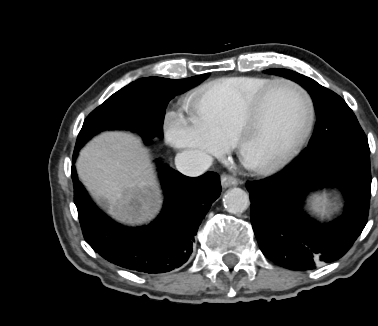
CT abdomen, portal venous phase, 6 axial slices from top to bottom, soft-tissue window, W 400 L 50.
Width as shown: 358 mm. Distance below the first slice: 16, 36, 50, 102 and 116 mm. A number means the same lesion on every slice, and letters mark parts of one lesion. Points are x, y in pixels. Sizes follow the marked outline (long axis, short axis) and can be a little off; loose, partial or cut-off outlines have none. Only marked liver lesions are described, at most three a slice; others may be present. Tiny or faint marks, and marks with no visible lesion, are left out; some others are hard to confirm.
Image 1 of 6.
(1) There is an oval hypoattenuating mass lesion in the right liver lobe. This slice passes near its upper end. It is hypoattenuating to the liver parenchyma by about 45 HU (60 versus 105 HU). It lies at (135, 203).
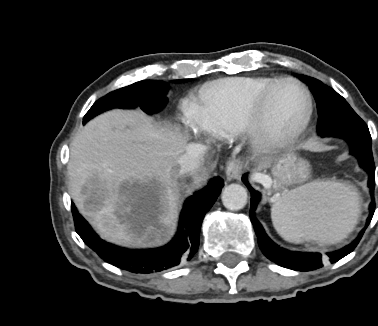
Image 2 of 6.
There are three marked areas on this slice; they are parts of two liver lesions. (1a) 67 x 59 mm rounded hypoattenuating, poorly enhancing part in the right lobe, at (140, 206). (1b) Hypoattenuating part, 38 x 29 mm, in the right lobe, at (93, 195). (2) 9 x 7 mm hypoattenuating lesion in the liver, at (176, 168). Lesion 2 is too small to characterize. Part 1a measures about 40 HU against about 100 HU in the liver around it.
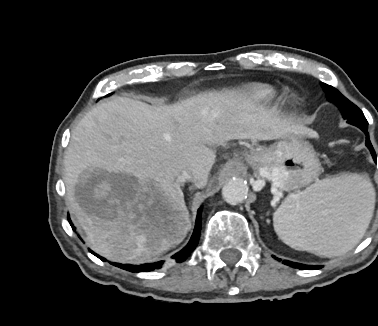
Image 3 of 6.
(1) A large poorly enhancing, hypoattenuating mass lesion is seen in the right hepatic lobe. It is hypoattenuating to the liver parenchyma by about 50 HU (55 versus 105 HU). Position: (132, 206).
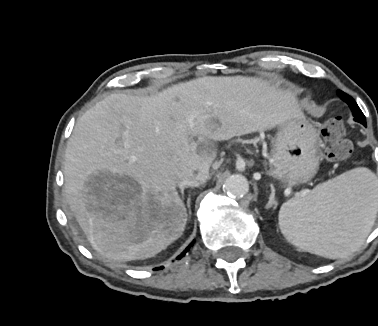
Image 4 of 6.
Four marked liver lesions are seen on this slice. (1) 102 x 66 mm poorly enhancing, hypoattenuating lesion in the right hepatic lobe, at (129, 215). (3) Rounded hypoattenuating lesion, in the left hepatic lobe, at (213, 123). This slice passes near its upper end. (4) Ovoid hypoattenuating, poorly enhancing lesion in the liver, at (204, 146). It is larger on the slices below. Lesion 1 measures about 60 HU against about 100 HU in the liver around it.
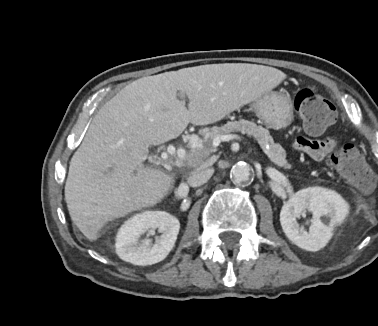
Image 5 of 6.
(5) A hypoattenuating focal lesion is seen in the right lobe; it measures about 4 mm on this slice. At this size it is too small to characterize. Location on the image: (134, 172).
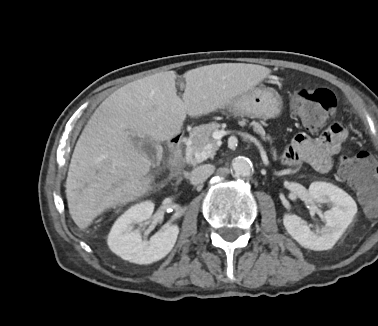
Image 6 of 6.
No marked lesion here.
IMPRESSION: Six marked liver lesions are seen on these slices in both lobes.